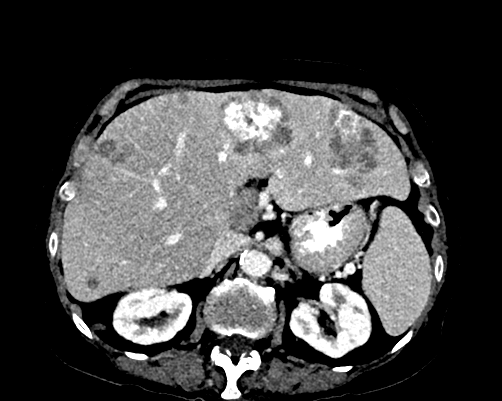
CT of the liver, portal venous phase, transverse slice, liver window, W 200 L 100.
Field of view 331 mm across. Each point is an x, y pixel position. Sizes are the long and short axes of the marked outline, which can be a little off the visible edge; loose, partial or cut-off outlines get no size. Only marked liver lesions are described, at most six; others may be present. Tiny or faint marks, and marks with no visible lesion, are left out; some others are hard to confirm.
Four marked liver lesions are seen on this slice. (1) Mass lesion with heterogeneous enhancement in the left liver lobe, at (257, 121). (2) 55 by 32 mm heterogeneously enhancing mass in the left liver lobe, at (353, 144). (3) Ovoid hypoattenuating focal lesion, mostly in the right hepatic lobe, at (108, 149). It is larger on the slices above. (4) Hypoattenuating lesion, 8 mm, in the right hepatic lobe, at (92, 282). At this size, lesion 4 is too small to characterize. Lesion 1 may consist of adjoining lesions.